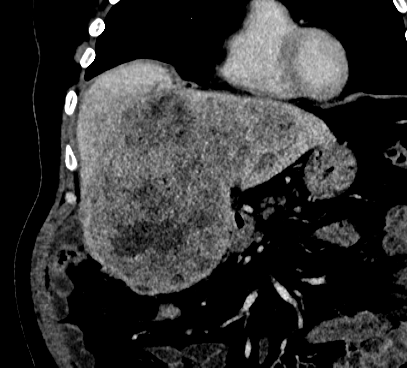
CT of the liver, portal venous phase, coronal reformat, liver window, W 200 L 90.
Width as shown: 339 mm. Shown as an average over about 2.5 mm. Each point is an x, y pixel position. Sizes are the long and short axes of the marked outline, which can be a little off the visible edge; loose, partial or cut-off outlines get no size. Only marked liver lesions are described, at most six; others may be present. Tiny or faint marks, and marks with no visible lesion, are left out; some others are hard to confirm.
There is a large hypoattenuating mass in the liver, subcapsular. It measures about 65 HU against about 95 HU in the liver around it. It is partially enhancing, ranging from about 25 to 90 HU. It could be a cluster of lesions or two adjacent lesions that have merged. Position: (154, 222).